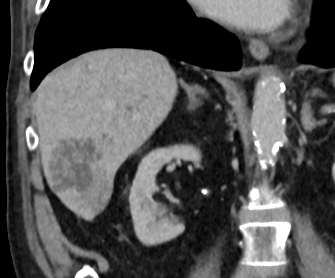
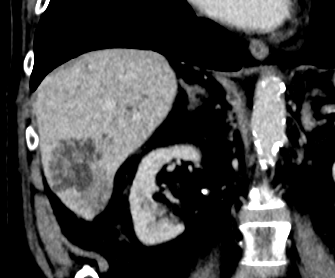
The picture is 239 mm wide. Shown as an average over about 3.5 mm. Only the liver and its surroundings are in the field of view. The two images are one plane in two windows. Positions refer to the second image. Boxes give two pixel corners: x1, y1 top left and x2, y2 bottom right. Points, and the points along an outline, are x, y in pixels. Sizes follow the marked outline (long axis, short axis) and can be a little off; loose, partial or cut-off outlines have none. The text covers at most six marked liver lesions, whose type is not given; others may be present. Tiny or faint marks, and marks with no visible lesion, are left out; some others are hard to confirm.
CT of the liver, portal venous phase, coronal reformat, soft-tissue window, then liver window.
Hypoattenuating lesion in the right lobe, subcapsular. It measures about 60 HU against about 100 HU in the liver around it. It enhances only in part, measuring from about 30 to 85 HU. Position: (73, 168).